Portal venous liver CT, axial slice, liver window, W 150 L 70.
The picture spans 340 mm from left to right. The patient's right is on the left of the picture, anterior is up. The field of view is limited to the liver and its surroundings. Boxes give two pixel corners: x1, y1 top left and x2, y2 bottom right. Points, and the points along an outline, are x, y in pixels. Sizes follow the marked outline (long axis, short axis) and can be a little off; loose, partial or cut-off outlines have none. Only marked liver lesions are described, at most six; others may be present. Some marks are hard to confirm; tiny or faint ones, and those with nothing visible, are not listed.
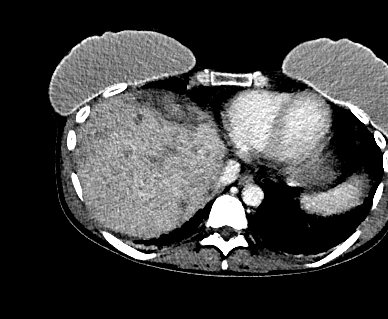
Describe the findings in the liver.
There are four marked areas on this slice; they are parts of three liver lesions. (1a) Large hypoattenuating, poorly enhancing part in the liver, subcapsular, at (171, 107). It is larger on the slices below. (2) Hypoattenuating lesion, mostly in the right hepatic lobe, at (159, 160). It is larger on the slices above. (3) Hypoattenuating, poorly enhancing focal lesion, 12 x 9 mm, in the liver, within x1=178 y1=200 x2=188 y2=212. (1b) Hypoattenuating part, in the right lobe, at (139, 117). It is larger on the slices below.
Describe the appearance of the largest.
Part 1a is hypoattenuating to the liver parenchyma by about 35 HU (45 versus 80 HU).